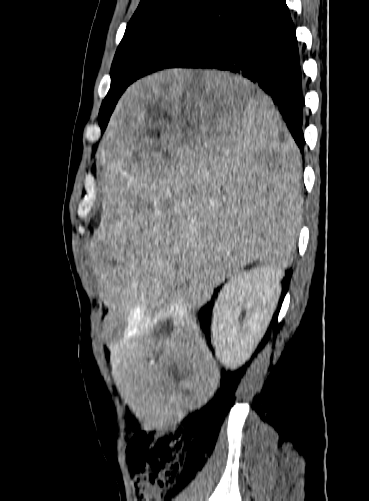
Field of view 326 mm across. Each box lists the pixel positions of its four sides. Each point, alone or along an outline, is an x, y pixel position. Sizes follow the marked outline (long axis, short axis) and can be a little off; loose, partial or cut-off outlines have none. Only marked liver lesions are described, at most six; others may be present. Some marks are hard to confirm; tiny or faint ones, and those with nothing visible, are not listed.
Liver CT, sagittal reconstruction, narrow liver window (level 70, width 180 HU).
At least six marked liver lesions are seen on this plane. (1) Large slightly hypoattenuating mass mainly in the right lobe, subcapsular, at (170, 136). (2) Large lesion in the right lobe, at (175, 372). (3) 26 x 16 mm slightly hypoattenuating lesion in the right hepatic lobe, anteriorly, within left=107, top=315, right=125, bottom=343. (4) Mildly hypoattenuating lesion in the right lobe, toward the back, at (265, 159). (5) Faintly hypoattenuating focal lesion in the right hepatic lobe, toward the front, at (137, 205). (6) Hypoattenuating lesion, 11 x 9 mm, in the right lobe, toward the back, within left=278, top=131, right=287, bottom=142. Lesion 1 is hypoattenuating to the liver parenchyma by about 10 HU (70 versus 80 HU).